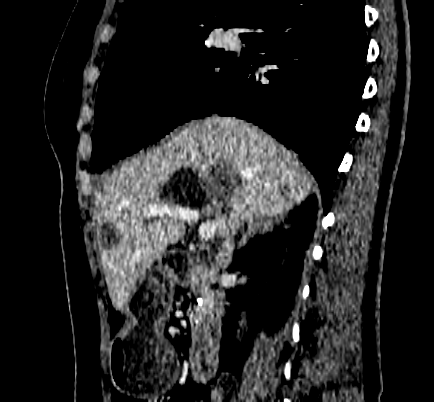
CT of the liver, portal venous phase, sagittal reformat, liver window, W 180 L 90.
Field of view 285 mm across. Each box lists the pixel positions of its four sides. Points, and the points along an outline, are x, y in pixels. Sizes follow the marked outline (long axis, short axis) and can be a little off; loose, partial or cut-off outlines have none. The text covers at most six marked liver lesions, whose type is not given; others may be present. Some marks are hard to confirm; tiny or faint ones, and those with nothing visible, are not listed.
Three marked liver lesions are seen on this plane. (1) 55 by 36 mm hypoattenuating mass in the liver, within left=160, top=162, right=241, bottom=215. (2) 17 by 14 mm poorly enhancing, hypoattenuating focal lesion in the left hepatic lobe, within left=100, top=226, right=120, bottom=249. (3) Hypoattenuating focal lesion, 8 by 6 mm, in the liver, within left=280, top=186, right=289, bottom=197. At this size, lesion 3 is too small to characterize. Lesion 1 is hypoattenuating to the liver parenchyma by about 70 HU (35 versus 105 HU). It enhances only in part.